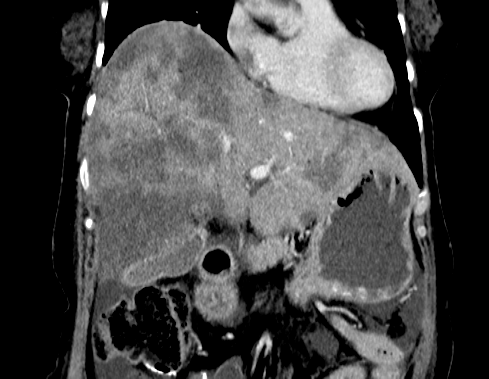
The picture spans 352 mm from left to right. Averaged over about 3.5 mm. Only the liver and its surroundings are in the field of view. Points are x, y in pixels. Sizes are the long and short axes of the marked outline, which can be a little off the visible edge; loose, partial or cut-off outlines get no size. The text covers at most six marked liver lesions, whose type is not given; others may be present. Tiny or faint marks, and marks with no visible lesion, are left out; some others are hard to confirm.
Liver CT, coronal reconstruction, narrow liver window (level 50, width 200 HU).
FINDINGS: Four focal liver lesions are marked on this plane. (1) Large hypoattenuating mass lesion, in the liver, at (205, 76). (2) Large hypoattenuating lesion, in the left liver lobe, at (325, 173). (3) 1.2 x 1.0 cm rounded hypoattenuating focal lesion in the left liver lobe, at (307, 218). (4) Hypoattenuating focal lesion, in the left liver lobe, at (286, 231). This plane passes near its edge. Lesion 1's attenuation is about 35 HU; the adjacent liver is about 55 HU. Its outline is notched, as when neighboring lesions touch.
Impression: Four liver lesions on this plane. All are hypoattenuating to the liver.